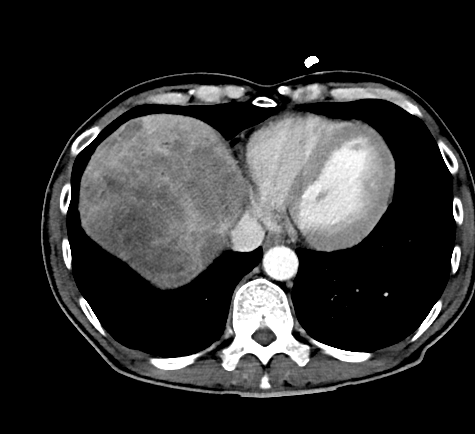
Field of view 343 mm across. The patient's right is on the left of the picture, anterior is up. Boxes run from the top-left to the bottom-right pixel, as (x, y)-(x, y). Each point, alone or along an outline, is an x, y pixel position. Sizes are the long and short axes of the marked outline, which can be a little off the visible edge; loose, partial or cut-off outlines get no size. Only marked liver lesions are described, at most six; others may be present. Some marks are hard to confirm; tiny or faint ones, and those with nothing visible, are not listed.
CT of the upper abdomen, axial slice, liver window, W 200 L 70.
Findings: There is a large hypoattenuating lesion in the liver. Its attenuation is about 60 HU; the adjacent liver is about 80 HU. Its outline is notched, as when neighboring lesions touch. Location on the image: (146, 199).
Impression: Large hypoattenuating lesion in the liver on this slice.